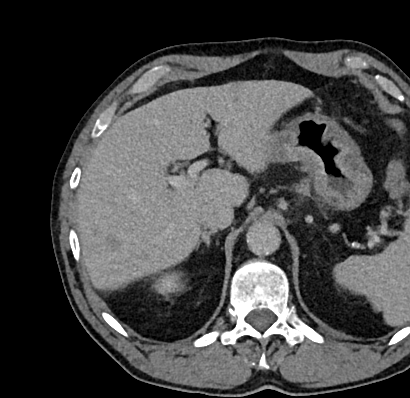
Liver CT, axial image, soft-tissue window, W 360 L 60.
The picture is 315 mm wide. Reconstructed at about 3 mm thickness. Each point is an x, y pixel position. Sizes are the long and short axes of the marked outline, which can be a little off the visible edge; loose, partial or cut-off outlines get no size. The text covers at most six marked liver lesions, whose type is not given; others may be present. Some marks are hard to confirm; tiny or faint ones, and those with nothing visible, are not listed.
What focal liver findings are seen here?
An ovoid hypoattenuating focal lesion is seen in the right liver lobe; it measures about 14 x 10 mm on this slice.
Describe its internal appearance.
Its attenuation is about 60 HU; the adjacent liver is about 85 HU.
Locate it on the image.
Position: (113, 243).